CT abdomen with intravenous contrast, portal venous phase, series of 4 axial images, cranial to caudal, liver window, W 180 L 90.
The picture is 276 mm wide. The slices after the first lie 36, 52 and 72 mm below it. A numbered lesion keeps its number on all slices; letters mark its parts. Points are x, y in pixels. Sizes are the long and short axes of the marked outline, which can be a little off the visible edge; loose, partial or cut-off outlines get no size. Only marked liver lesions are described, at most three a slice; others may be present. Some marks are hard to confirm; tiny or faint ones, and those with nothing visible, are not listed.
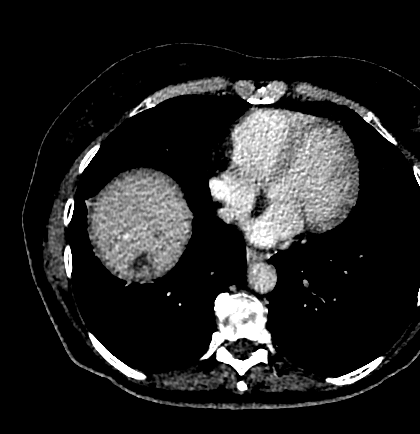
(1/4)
(1) A hypoattenuating, poorly enhancing lesion is seen in the right hepatic lobe; it measures about 16 x 13 mm on this slice. Its attenuation is about 40 HU; the adjacent liver is about 105 HU.
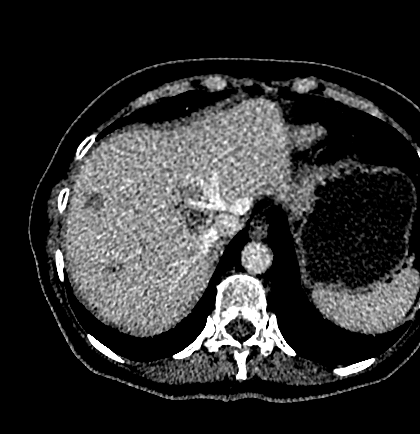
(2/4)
Three focal liver lesions are marked on this slice. (2) Poorly enhancing, hypoattenuating lesion in the liver, at (195, 219). This slice passes near its upper end. (3) 10 x 9 mm rounded hypoattenuating lesion in the right hepatic lobe, at (94, 202). (4) Hypoattenuating lesion in the right liver lobe, at (114, 268). This slice passes near its upper end. Lesion 2's attenuation is about 55 HU; the adjacent liver is about 105 HU.
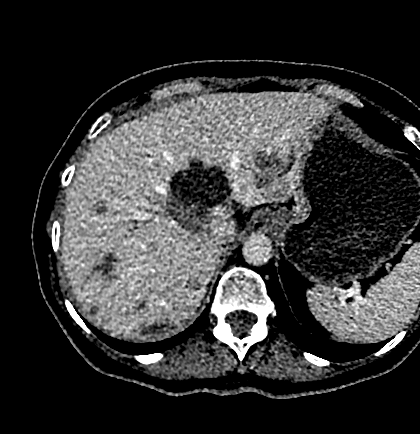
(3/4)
At least six marked liver lesions are seen on this slice. (2) Hypoattenuating mass, 51 x 40 mm, in the liver, at (195, 192). (5) Hypoattenuating lesion mostly in the left hepatic lobe, at (268, 167). (4) 18 x 16 mm poorly enhancing, hypoattenuating lesion in the right liver lobe, at (105, 269). Lesion 2's attenuation is about 25 HU; the adjacent liver is about 105 HU. It enhances only in part.
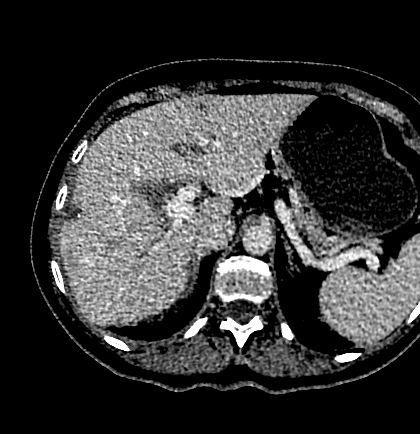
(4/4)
(6) A hypoattenuating lesion is seen in the right hepatic lobe; it measures about 8 mm on this slice. It is too small to characterize. Position: (72, 213).
Summary: The scan holds more than 15 marked liver lesions in both lobes.